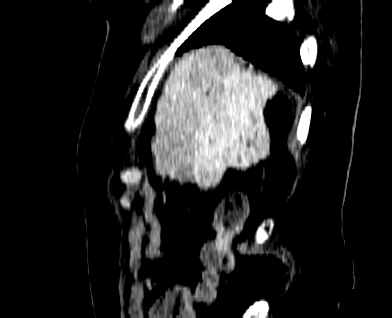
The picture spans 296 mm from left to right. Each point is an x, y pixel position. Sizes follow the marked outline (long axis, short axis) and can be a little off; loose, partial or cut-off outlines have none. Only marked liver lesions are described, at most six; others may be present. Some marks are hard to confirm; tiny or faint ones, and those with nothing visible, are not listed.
CT abdomen, sagittal reformat, liver window, W 180 L 50.
FINDINGS: This plane shows at least two marked liver lesions. (1) Ovoid hypoattenuating lesion, 14 by 8 mm, in the right liver lobe, at (195, 79). (2) Hypoattenuating focal lesion in the right hepatic lobe, at (255, 118). Lesion 1 measures about 75 HU against about 95 HU in the liver around it.
Summary: Multiple liver lesions in the right lobe.